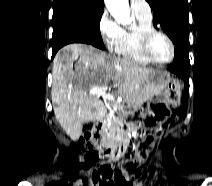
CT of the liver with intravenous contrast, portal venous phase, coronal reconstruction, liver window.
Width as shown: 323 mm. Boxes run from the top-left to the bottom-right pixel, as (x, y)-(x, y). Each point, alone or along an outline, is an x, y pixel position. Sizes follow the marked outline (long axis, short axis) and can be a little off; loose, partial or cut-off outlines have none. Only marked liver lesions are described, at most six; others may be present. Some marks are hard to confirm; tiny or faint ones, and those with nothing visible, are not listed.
This plane shows four marked areas, which belong to three liver lesions. (1a) Large lobulated hypoattenuating part, in the liver, at (82, 76). (2) Hypoattenuating mass lesion, in the left lobe, at (156, 77). (1b) Ovoid slightly hypoattenuating part, 20 by 12 mm, mainly in the right lobe, outline (68, 50) (71, 50) (72, 51) (72, 54) (70, 56) (70, 57) (69, 58) (67, 58) (66, 57) (62, 57) (62, 55) (60, 54) (60, 51) (66, 51) (67, 53) (68, 52). (3) Hypoattenuating lesion, 7 mm, in the liver, outline (93, 108) (95, 109) (95, 111) (92, 111) (92, 109). Lesion 3 is too small to characterize. Part 1a is hypoattenuating to the liver parenchyma by about 20 HU (95 versus 115 HU). Its outline is notched, as when neighboring lesions touch.